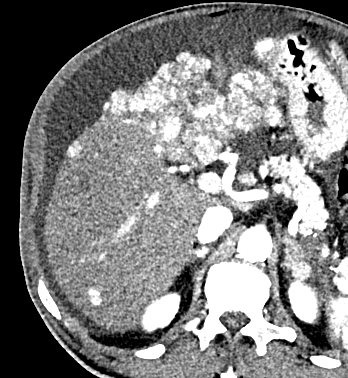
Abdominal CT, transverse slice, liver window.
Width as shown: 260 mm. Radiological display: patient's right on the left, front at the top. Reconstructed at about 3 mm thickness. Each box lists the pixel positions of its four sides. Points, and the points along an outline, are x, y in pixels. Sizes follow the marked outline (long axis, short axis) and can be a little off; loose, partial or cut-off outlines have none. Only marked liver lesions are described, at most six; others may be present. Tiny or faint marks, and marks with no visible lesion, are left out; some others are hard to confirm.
FINDINGS: At least three marked liver lesions are seen on this slice. (1) Large hyperattenuating mass mostly in the left hepatic lobe, at (231, 99). (2) 14 by 10 mm ovoid hyperattenuating lesion in the right lobe, toward the back, outline (90, 289) (96, 289) (101, 294) (102, 302) (100, 305) (94, 306) (90, 302) (90, 299) (88, 297) (88, 291). (3) 13 by 10 mm ovoid hyperattenuating lesion in the right hepatic lobe, outline (72, 142) (78, 142) (81, 145) (79, 154) (75, 158) (71, 158) (68, 155) (68, 147). Lesion 1's attenuation is about 75 HU; the adjacent liver is about 30 HU. It is heterogeneous.
Summary: Multiple liver lesions in both lobes. All are hyperattenuating to the liver.